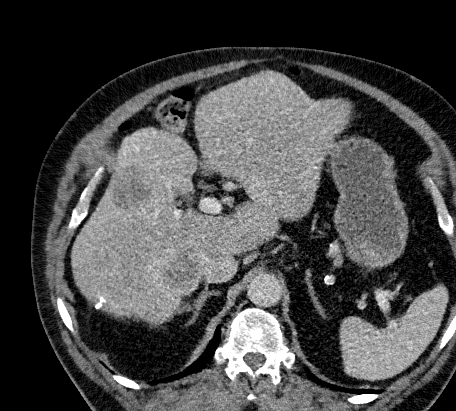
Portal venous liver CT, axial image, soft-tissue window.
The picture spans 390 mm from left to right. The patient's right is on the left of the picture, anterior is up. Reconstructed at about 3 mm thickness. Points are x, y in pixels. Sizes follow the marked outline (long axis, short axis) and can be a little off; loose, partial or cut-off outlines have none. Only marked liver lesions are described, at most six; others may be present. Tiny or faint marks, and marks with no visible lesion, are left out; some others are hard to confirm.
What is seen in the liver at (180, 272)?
Poorly enhancing, hypoattenuating lesion mostly in the right hepatic lobe, about 38 by 30 mm. It measures about 55 HU against about 95 HU in the liver around it.
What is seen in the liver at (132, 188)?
Rounded poorly enhancing, hypoattenuating lesion mainly in the right lobe, about 38 by 34 mm. Its attenuation is about 55 HU; the adjacent liver is about 95 HU.